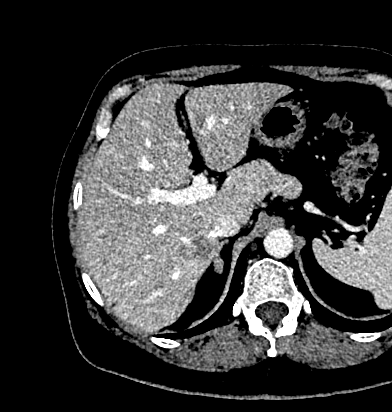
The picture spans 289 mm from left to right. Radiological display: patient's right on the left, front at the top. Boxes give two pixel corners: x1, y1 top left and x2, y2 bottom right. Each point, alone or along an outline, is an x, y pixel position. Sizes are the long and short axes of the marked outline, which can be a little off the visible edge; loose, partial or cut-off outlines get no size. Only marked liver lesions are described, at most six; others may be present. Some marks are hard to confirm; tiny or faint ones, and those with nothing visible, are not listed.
Abdominal CT with intravenous contrast, portal venous phase, axial slice, liver window, W 180 L 70.
{"findings": "There is a rounded hypoattenuating lesion in the right hepatic lobe, measuring about 17 by 14 mm.", "appearance": "It is hypoattenuating to the liver parenchyma by about 25 HU (65 versus 90 HU).", "position": "198,238 205,239 210,245 210,253 204,259 196,257 193,253 193,242.", "impression": "Rounded hypoattenuating lesion in the right hepatic lobe, 1.7 cm on this slice."}